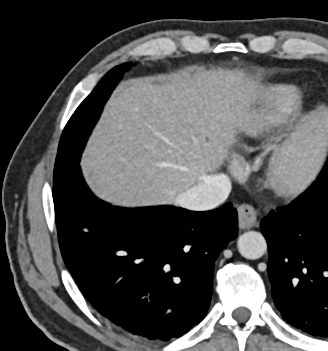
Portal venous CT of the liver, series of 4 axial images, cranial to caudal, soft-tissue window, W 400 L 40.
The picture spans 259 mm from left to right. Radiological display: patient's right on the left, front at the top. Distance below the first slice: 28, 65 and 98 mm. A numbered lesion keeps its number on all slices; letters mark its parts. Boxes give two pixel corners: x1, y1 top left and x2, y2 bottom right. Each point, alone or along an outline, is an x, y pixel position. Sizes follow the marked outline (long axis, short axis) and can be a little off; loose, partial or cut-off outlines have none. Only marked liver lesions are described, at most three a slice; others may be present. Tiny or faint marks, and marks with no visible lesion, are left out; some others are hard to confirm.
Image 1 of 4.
(1) There is a hypoattenuating lesion in the left liver lobe, measuring about 4 mm. At this size it is too small to characterize. Position: x1=205 y1=137 x2=208 y2=141.
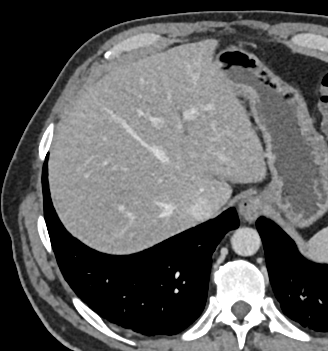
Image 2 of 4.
No liver lesion is outlined on this slice. Liver attenuation is about 85 HU.
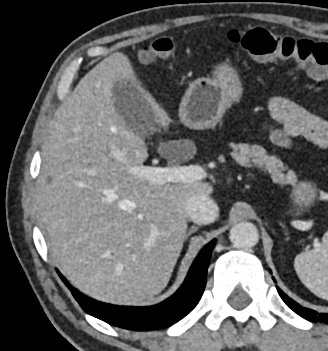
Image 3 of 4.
(2) A hypoattenuating focal lesion is seen in the right lobe; it measures about 7 mm on this slice. At this size it is too small to characterize. Location on the image: x1=46 y1=176 x2=52 y2=183.
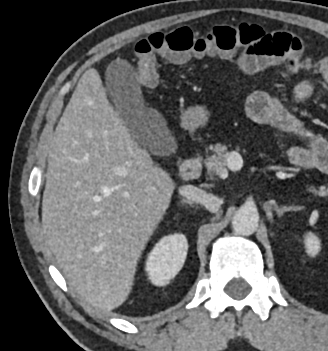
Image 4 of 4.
No liver lesion is outlined on this slice. Liver attenuation is about 80 HU.
Summary: The scan holds two marked liver lesions in both lobes.